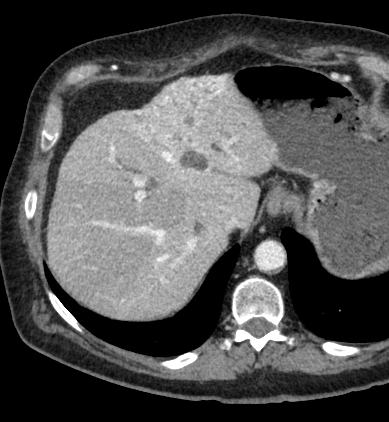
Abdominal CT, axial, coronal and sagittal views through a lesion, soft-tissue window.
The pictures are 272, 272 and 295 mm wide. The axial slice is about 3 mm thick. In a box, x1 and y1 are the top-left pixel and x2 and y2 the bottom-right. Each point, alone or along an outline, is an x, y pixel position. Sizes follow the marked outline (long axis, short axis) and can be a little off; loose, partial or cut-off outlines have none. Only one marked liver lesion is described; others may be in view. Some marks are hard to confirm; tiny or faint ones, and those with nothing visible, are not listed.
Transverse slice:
This slice shows a hypoattenuating lesion in the liver, about 20 by 12 mm. It measures about 35 HU against about 130 HU in the liver around it. Its margin is well defined. Its bounding box is x1=180 y1=150 x2=207 y2=169.
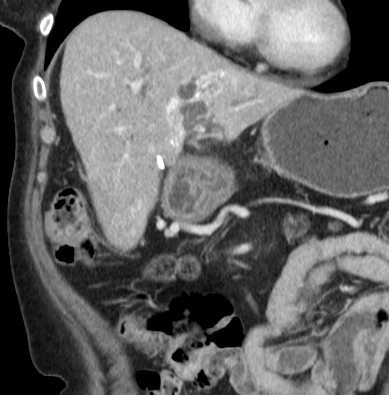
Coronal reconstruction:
28 by 19 mm overall. Location on the image: x1=178 y1=83 x2=206 y2=122.
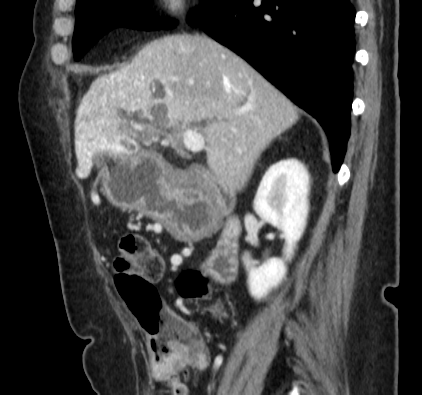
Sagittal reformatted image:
29 by 12 mm overall. Location on the image: x1=150 y1=82 x2=166 y2=122.
Summary: Hypoattenuating lesion in the liver.